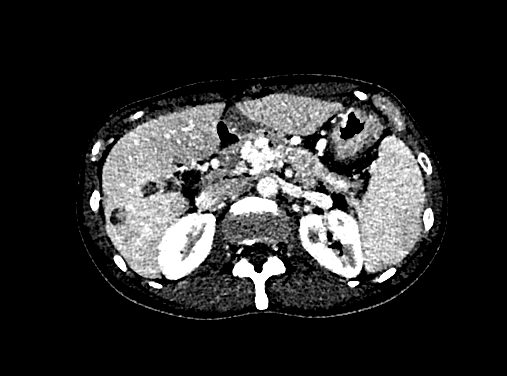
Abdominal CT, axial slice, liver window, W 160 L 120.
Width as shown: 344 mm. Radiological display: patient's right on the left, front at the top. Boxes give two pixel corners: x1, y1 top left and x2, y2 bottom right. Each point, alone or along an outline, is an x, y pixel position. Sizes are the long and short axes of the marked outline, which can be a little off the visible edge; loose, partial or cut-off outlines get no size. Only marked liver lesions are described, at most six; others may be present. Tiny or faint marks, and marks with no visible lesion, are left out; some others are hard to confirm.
This slice shows at least three marked areas, which belong to at least two liver lesions. (1a) 1.3 x 1.0 cm hypoattenuating part in the right hepatic lobe, within x1=142 y1=181 x2=160 y2=196. (2) 1.2 x 1.0 cm hypoattenuating lesion in the right lobe, within x1=109 y1=209 x2=124 y2=224. (1b) 0.9 cm hypoattenuating part in the right liver lobe, within x1=162 y1=181 x2=175 y2=191. Part 1a is hypoattenuating to the liver parenchyma by about 80 HU (80 versus 160 HU). It is well defined.